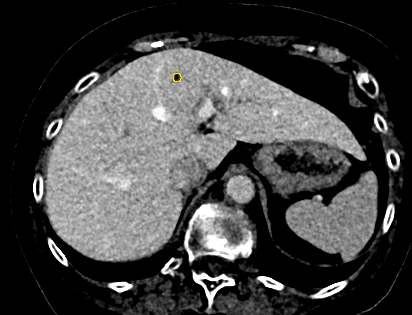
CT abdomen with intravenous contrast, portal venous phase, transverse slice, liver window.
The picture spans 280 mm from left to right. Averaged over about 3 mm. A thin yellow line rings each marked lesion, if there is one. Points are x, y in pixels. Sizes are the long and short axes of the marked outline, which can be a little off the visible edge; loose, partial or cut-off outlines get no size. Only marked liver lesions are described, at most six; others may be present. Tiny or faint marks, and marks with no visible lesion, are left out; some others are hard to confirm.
There is a hypoattenuating lesion in the left hepatic lobe, measuring about 5 mm. At this size it is too small to characterize.